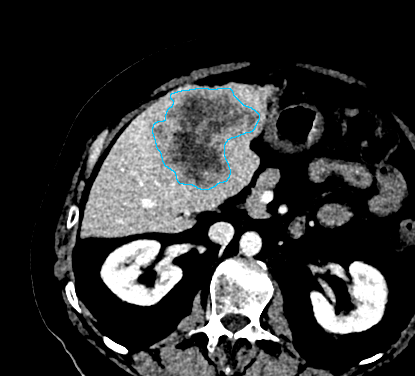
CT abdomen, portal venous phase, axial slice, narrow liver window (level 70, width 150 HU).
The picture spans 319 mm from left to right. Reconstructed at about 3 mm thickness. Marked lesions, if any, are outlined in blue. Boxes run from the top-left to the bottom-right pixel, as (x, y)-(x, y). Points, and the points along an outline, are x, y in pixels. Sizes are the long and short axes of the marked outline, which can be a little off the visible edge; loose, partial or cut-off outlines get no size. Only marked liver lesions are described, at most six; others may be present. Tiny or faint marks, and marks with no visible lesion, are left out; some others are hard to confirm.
A lobulated hypoattenuating lesion is seen mostly in the left hepatic lobe; it measures about 82 x 77 mm overall on this slice. It measures about 55 HU against about 100 HU in the liver around it. It enhances only in part, measuring from about 25 to 90 HU. It could be a cluster of lesions or two adjacent lesions that have merged.